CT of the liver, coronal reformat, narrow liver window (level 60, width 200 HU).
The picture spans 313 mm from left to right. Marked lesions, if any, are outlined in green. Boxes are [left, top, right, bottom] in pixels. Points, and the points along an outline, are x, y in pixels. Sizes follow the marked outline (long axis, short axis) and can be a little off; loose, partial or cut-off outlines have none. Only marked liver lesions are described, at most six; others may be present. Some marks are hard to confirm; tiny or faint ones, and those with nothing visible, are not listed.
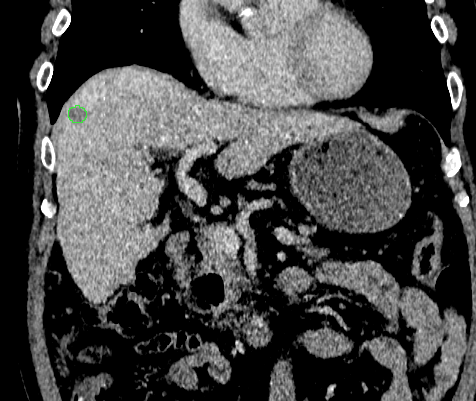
This plane shows a round hypoattenuating focal lesion in the right hepatic lobe, about 12 by 11 mm. It measures about 60 HU against about 90 HU in the liver around it.